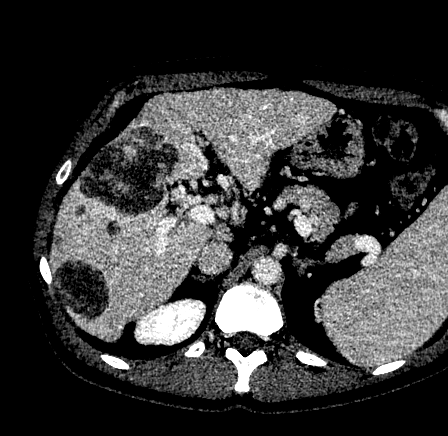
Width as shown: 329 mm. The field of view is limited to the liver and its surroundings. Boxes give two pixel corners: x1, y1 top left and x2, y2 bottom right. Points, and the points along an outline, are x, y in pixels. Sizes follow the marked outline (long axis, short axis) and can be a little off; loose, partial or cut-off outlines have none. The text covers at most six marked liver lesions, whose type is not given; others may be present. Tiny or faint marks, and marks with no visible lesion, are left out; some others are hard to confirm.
CT of the liver with intravenous contrast, portal venous phase, axial slice, liver window.
There are four marked areas on this slice; they are parts of two liver lesions. (1a) Oval hypoattenuating part, 7.7 x 5.8 cm, mainly in the right lobe, subcapsular, outline 140,127 153,129 165,142 176,149 178,157 164,181 164,194 161,200 146,211 137,214 124,214 113,206 84,194 80,188 80,179 94,155 101,148 113,142 129,130. (2) Oval hypoattenuating lesion, 4.7 x 3.6 cm, in the right lobe, toward the back, outline 67,261 81,262 98,270 101,273 107,289 107,303 98,316 94,318 88,318 76,313 65,305 58,297 55,273 56,270. (1b) Round poorly enhancing, hypoattenuating part, 1.0 x 1.0 cm, in the right hepatic lobe, outline 111,221 115,222 119,227 119,230 112,234 109,233 107,230 107,225. (1c) 0.7 x 0.5 cm hypoattenuating part in the right lobe, outline 79,207 83,207 84,210 81,214 76,213 76,210. Part 1a is hypoattenuating to the liver parenchyma by about 65 HU (50 versus 115 HU). It is partially enhancing, ranging from about 25 to 95 HU. Its margin is well defined.